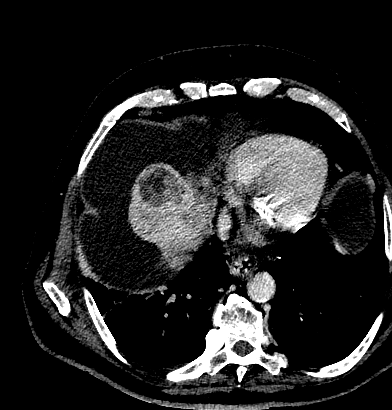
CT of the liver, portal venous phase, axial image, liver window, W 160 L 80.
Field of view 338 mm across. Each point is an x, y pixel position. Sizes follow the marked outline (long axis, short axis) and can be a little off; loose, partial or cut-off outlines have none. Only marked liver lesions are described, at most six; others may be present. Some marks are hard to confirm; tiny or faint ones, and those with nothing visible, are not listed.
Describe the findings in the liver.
Two focal liver lesions are marked on this slice. (1) Round poorly enhancing, hypoattenuating mass, 38 x 34 mm, in the liver, at (159, 186). (2) Hypoattenuating lesion in the liver, at (185, 216).
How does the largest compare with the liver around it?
Lesion 1 is hypoattenuating to the liver parenchyma by about 40 HU (50 versus 90 HU).